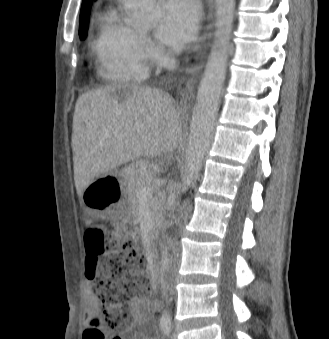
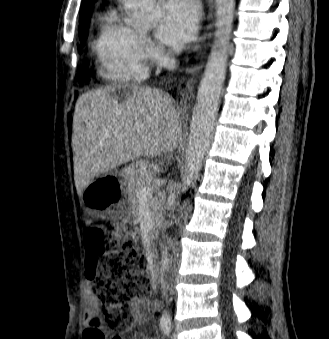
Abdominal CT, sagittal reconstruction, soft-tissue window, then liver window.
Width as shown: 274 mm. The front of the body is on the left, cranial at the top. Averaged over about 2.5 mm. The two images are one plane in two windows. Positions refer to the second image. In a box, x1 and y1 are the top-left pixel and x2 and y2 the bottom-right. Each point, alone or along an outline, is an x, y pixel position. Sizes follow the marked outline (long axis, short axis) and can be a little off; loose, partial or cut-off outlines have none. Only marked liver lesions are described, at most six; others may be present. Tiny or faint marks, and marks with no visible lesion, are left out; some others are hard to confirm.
{"findings": "This plane shows two marked liver lesions. (1) Hypoattenuating lesion in the left liver lobe, at (121, 92). (2) 3 mm hypoattenuating lesion in the left hepatic lobe, within x1=82 y1=122 x2=84 y2=125. At this size, lesion 2 is too small to characterize.", "appearance": "Lesion 1's attenuation is about 60 HU; the adjacent liver is about 90 HU.", "impression": "Multiple liver lesions in the left lobe."}